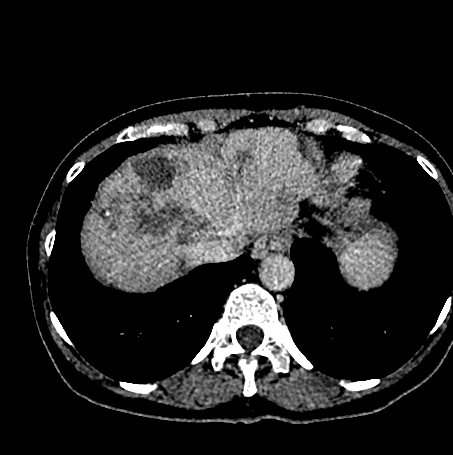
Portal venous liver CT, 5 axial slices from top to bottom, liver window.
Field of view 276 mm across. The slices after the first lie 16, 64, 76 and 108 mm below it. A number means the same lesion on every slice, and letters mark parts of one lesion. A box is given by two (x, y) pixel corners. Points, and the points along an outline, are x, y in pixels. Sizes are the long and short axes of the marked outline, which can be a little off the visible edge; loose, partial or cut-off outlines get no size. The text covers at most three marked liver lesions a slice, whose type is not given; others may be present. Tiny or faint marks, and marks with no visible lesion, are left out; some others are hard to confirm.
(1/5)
Two focal liver lesions are marked on this slice. (1) Large hypoattenuating mass mostly in the right hepatic lobe, at (139, 207). (2) Hypoattenuating focal lesion in the left hepatic lobe, at (240, 162). Lesion 1 is hypoattenuating to the liver parenchyma by about 35 HU (55 versus 90 HU). It enhances only in part, measuring from about 25 to 90 HU.
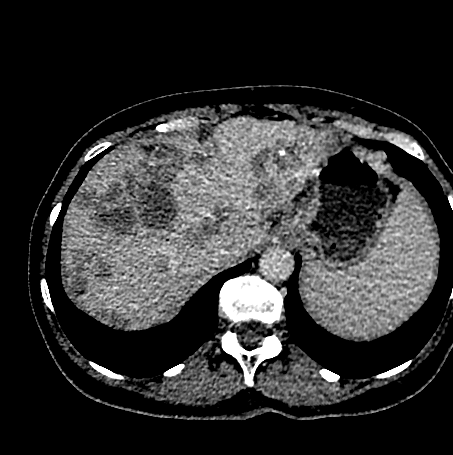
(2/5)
There are at least four marked areas on this slice; they are parts of at least two liver lesions. (1a) Lobulated hypoattenuating part mostly in the right hepatic lobe, 71 by 45 mm overall, within (78, 143)-(184, 235). (1b) Hypoattenuating part in the right liver lobe, subcapsular, at (84, 269). (3) Hypoattenuating lesion, in the liver, at (263, 163). Part 1a is hypoattenuating to the liver parenchyma by about 30 HU (55 versus 85 HU). It is partially enhancing, ranging from about 20 to 85 HU.
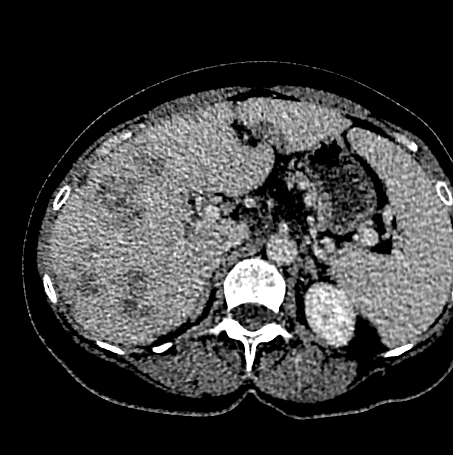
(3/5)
This slice shows four marked areas, which belong to two liver lesions. (1a) Hypoattenuating part mainly in the right lobe, at (116, 193). (1b) 29 by 17 mm oval hypoattenuating part in the right liver lobe, within (120, 269)-(147, 316). (4) Hypoattenuating lesion in the left liver lobe, at (276, 139). Part 1a is hypoattenuating to the liver parenchyma by about 20 HU (70 versus 90 HU). It enhances unevenly, from about 40 to 100 HU.
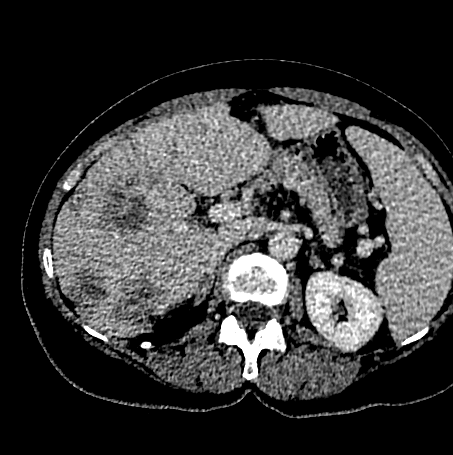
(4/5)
One marked liver lesion appears as four separate parts on this slice. (1a) 34 by 31 mm rounded hypoattenuating, poorly enhancing part in the right hepatic lobe, within (99, 183)-(148, 232). (1b) 35 by 29 mm hypoattenuating part in the right hepatic lobe, within (113, 277)-(166, 327). (1c) Hypoattenuating part, 26 by 26 mm, in the right lobe, subcapsular, within (67, 269)-(109, 310). Part 1a's attenuation is about 55 HU; the adjacent liver is about 90 HU.
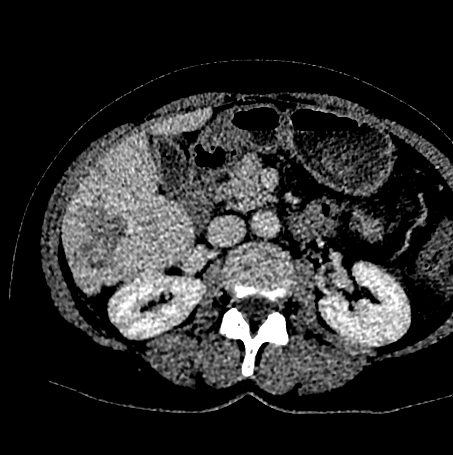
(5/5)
(1) There is a hypoattenuating mass lesion in the right hepatic lobe. It is larger on the slices above. Its attenuation is about 65 HU; the adjacent liver is about 95 HU. Position: (104, 232).
IMPRESSION: Four marked liver lesions are seen on these slices in both lobes.